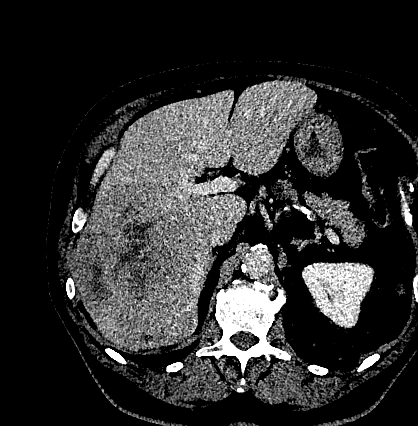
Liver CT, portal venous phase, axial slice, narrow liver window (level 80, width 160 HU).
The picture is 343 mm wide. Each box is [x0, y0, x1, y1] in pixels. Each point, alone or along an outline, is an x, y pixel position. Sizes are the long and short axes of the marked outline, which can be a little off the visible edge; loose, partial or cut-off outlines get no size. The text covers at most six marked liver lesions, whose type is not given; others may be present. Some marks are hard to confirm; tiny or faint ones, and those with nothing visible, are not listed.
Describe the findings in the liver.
A slightly hypoattenuating lesion is seen mostly in the right hepatic lobe; it measures about 124 by 96 mm on this slice.
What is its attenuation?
It is hypoattenuating to the liver parenchyma by about 10 HU (70 versus 80 HU).
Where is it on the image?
Its bounding box is [79, 182, 193, 331].